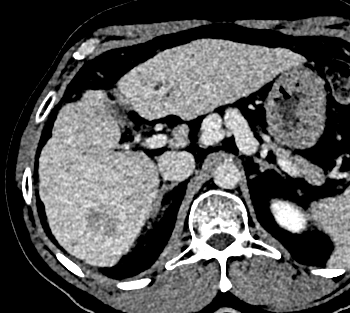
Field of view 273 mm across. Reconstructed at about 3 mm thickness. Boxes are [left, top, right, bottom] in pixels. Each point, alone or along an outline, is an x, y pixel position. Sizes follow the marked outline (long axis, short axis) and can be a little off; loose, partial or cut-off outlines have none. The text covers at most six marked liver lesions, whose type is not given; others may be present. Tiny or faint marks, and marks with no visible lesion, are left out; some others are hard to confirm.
CT of the upper abdomen, axial slice, liver window, W 180 L 80.
- Findings: This slice shows a hypoattenuating lesion in the right liver lobe, posteriorly, about 27 x 18 mm.
- Appearance: It is hypoattenuating to the liver parenchyma by about 30 HU (90 versus 120 HU).
- Position: 93,208 101,208 112,214 117,219 118,223 116,231 113,234 105,235 100,231 94,230 88,225 87,215 89,211.
- Impression: Hypoattenuating lesion in the right liver lobe, 2.7 cm on this slice.